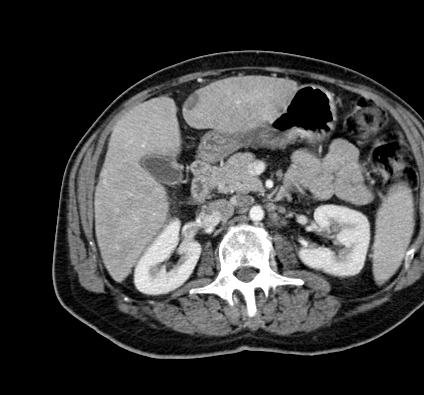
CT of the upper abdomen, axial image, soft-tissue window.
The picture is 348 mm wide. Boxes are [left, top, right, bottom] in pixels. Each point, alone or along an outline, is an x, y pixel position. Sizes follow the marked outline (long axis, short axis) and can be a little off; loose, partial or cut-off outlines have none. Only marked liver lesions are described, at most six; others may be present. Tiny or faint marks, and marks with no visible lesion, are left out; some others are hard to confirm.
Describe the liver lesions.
Hypoattenuating focal lesion in the liver, about 14 by 10 mm.
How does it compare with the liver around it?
Its attenuation is about 45 HU; the adjacent liver is about 100 HU.
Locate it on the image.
Its edge follows 191,95 197,95 198,101 192,109 187,109 184,106 184,103 186,99.